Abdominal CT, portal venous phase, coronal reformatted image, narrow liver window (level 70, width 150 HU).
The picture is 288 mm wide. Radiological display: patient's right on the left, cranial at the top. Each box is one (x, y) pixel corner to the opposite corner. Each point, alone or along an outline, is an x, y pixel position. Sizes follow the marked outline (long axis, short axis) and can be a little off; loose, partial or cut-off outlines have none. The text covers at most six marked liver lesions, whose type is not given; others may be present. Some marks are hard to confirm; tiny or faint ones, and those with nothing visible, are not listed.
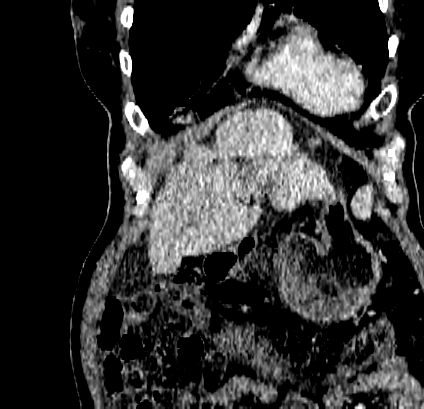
A hypoattenuating lesion is seen in the left lobe. It measures about 65 HU against about 90 HU in the liver around it. It is partially enhancing, ranging from about 35 to 90 HU. It may consist of adjoining lesions. Location on the image: (247, 171).